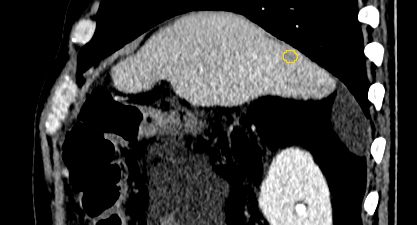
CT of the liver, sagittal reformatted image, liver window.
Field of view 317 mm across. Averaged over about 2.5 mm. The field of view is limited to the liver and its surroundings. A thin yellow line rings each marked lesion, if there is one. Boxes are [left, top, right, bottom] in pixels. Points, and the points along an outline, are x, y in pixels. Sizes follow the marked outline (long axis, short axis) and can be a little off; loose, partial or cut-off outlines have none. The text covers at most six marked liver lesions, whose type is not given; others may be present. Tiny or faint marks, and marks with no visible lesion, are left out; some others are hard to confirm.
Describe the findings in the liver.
Rounded hypoattenuating focal lesion in the right liver lobe, toward the back, about 10 by 8 mm.
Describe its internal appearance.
Its attenuation is about 70 HU; the adjacent liver is about 90 HU.